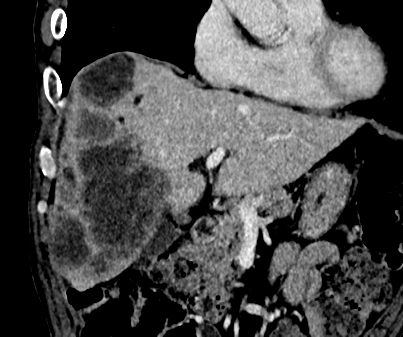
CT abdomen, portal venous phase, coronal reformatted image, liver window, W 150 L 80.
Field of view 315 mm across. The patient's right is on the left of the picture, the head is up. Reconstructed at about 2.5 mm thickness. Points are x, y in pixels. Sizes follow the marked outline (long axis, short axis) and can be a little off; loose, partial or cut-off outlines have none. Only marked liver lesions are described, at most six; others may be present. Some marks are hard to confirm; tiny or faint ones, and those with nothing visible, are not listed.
Description: One marked liver lesion appears as two separate parts on this plane. (1a) Poorly enhancing, hypoattenuating part, 130 x 91 mm, in the right hepatic lobe, at (121, 199). (1b) 49 x 35 mm hypoattenuating part in the right liver lobe, abutting the liver capsule, at (104, 83). Part 1a's attenuation is about 40 HU; the adjacent liver is about 80 HU.